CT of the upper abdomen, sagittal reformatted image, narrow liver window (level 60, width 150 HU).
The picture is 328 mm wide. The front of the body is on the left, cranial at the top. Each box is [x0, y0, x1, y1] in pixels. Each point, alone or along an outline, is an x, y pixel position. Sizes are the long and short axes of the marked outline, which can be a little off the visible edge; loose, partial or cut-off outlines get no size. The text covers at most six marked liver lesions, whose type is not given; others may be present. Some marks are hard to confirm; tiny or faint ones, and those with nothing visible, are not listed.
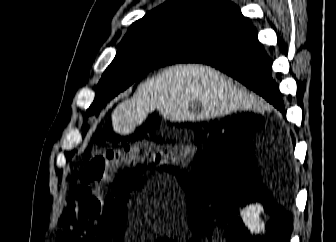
FINDINGS: A hypoattenuating focal lesion is seen in the liver; it measures about 1.7 x 1.4 cm on this plane. It measures about 45 HU against about 75 HU in the liver around it. Position: [189, 98, 202, 114].
Conclusion: Hypoattenuating focal lesion in the liver, 1.7 cm on this plane.